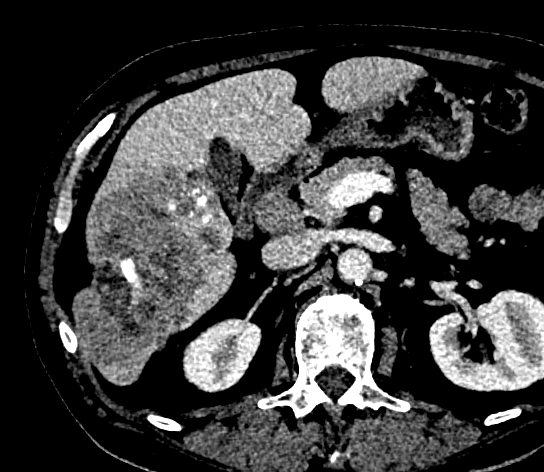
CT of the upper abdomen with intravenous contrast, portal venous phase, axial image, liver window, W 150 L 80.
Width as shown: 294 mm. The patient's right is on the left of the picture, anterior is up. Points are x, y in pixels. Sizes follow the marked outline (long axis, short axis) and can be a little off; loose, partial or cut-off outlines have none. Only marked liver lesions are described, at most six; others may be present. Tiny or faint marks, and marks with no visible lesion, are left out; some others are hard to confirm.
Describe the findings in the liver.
There is a hypoattenuating lesion in the right hepatic lobe, abutting the liver capsule, measuring about 121 by 72 mm.
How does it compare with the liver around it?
Its attenuation is about 70 HU; the adjacent liver is about 100 HU. Its attenuation is heterogeneous, from about 35 to 105 HU.